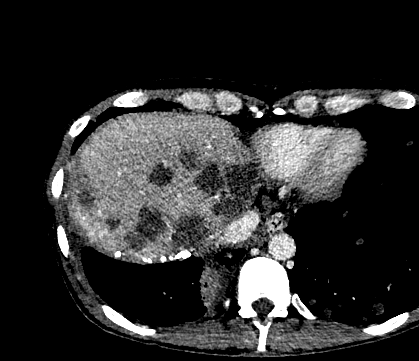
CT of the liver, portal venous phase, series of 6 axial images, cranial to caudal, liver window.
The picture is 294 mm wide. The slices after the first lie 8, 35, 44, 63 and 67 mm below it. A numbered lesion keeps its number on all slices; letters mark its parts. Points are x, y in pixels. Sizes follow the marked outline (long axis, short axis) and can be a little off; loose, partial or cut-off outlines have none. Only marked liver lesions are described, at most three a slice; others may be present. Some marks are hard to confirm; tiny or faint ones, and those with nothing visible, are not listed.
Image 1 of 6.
There are six marked areas on this slice; they are parts of four liver lesions. (1a) Lobulated hypoattenuating part in the liver, 61 x 47 mm overall, at (233, 187). (1b) 35 x 23 mm ovoid hypoattenuating, poorly enhancing part in the right liver lobe, toward the back, at (151, 224). (2) 31 x 23 mm ovoid hypoattenuating, poorly enhancing mass mainly in the right lobe, at (187, 231). Part 1a's attenuation is about 35 HU; the adjacent liver is about 95 HU. It enhances only in part, measuring from about 15 to 75 HU.
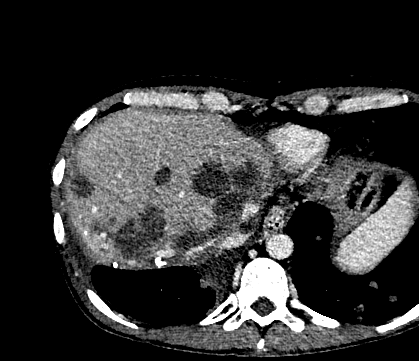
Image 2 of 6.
There are five marked areas on this slice; they are parts of four liver lesions. (1a) 51 x 41 mm poorly enhancing, hypoattenuating part in the liver, at (231, 188). (1b) Poorly enhancing, hypoattenuating part, 45 x 39 mm, in the right lobe, posteriorly, at (139, 238). (2) Hypoattenuating, poorly enhancing focal lesion in the right liver lobe, toward the back, at (188, 237). Part 1a measures about 40 HU against about 90 HU in the liver around it.
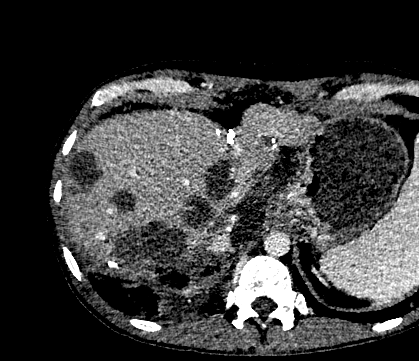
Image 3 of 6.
Three marked liver lesions are seen on this slice. (1) Hypoattenuating, poorly enhancing mass lesion mostly in the right hepatic lobe, 105 x 38 mm overall, at (161, 244). (3) Hypoattenuating, poorly enhancing lesion, 32 x 26 mm, in the right hepatic lobe, at (82, 171). (4) 17 x 15 mm hypoattenuating focal lesion in the right liver lobe, at (124, 201). Lesion 1's attenuation is about 35 HU; the adjacent liver is about 90 HU. Its outline is notched, as when neighboring lesions touch.
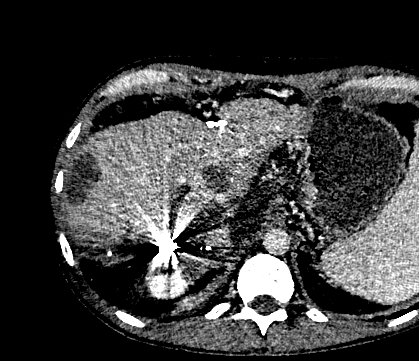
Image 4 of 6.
At least two marked liver lesions are seen on this slice. (3) 38 x 24 mm hypoattenuating, poorly enhancing lesion in the right lobe, at (84, 172). (1) Rounded poorly enhancing, hypoattenuating lesion, in the liver, at (217, 178). This slice passes near its lower end. Lesion 3 is hypoattenuating to the liver parenchyma by about 60 HU (35 versus 95 HU).
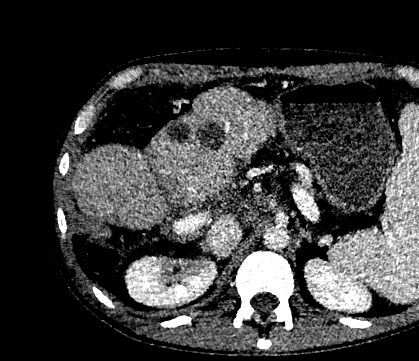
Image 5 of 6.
Three marked liver lesions are seen on this slice. (5) Round hypoattenuating focal lesion, 21 x 19 mm, in the liver, at (211, 135). (6) Rounded hypoattenuating lesion, 18 x 16 mm, in the liver, abutting the liver capsule, at (178, 131). (7) Hypoattenuating focal lesion, in the liver, at (239, 163). It is larger on the slices above. Lesion 5 measures about 40 HU against about 95 HU in the liver around it. Its margin is well defined.
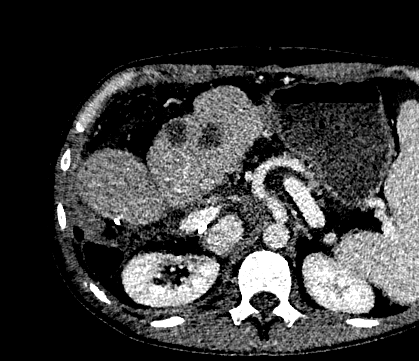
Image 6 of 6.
This slice shows two marked liver lesions. (6) 19 x 17 mm hypoattenuating, poorly enhancing focal lesion in the liver, subcapsular, at (177, 131). (5) 19 x 17 mm hypoattenuating lesion in the liver, at (210, 136). Lesion 6 measures about 35 HU against about 90 HU in the liver around it.
Impression: These slices show nine marked liver lesions. The largest has a longest axial diameter of 107 mm over all slices, spans 76 mm from top to bottom and holds about 120 mL.